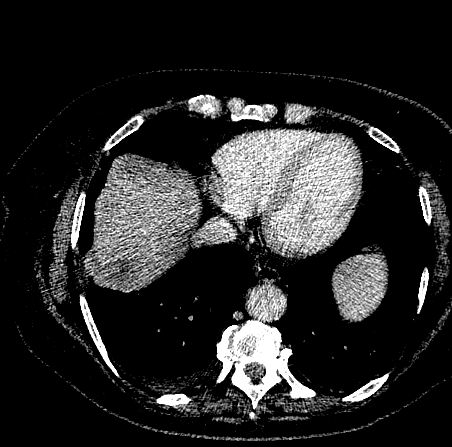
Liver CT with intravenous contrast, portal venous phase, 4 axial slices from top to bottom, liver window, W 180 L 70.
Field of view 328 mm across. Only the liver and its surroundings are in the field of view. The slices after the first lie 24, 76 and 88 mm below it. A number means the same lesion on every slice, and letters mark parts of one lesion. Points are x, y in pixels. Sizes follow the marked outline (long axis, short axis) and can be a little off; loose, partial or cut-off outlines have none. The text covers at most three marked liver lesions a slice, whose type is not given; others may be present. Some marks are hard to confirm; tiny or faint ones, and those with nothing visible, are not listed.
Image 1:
At least two marked liver lesions are seen on this slice. (1) Hypoattenuating lesion in the liver, subcapsular, at (150, 174). It is larger on the slices below. (2) Hypoattenuating lesion in the right lobe, at (127, 268). This slice passes near its upper end. Lesion 1 is hypoattenuating to the liver parenchyma by about 20 HU (65 versus 85 HU).
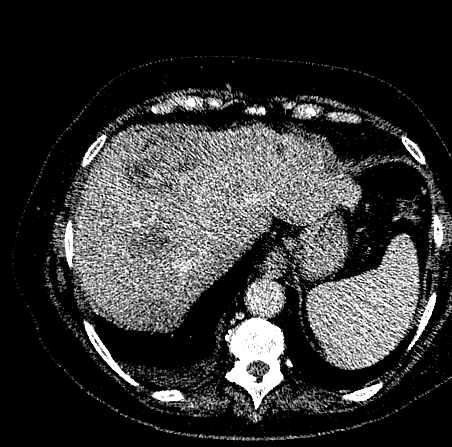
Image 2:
At least four marked liver lesions are seen on this slice. (1) Hypoattenuating mass lesion, 61 by 47 mm, in the liver, at (159, 158). (3) Hypoattenuating lesion mostly in the right hepatic lobe, at (153, 238). (4) 33 by 20 mm oval hypoattenuating mass lesion in the right liver lobe, posteriorly, at (151, 313). Lesion 1 measures about 65 HU against about 85 HU in the liver around it.
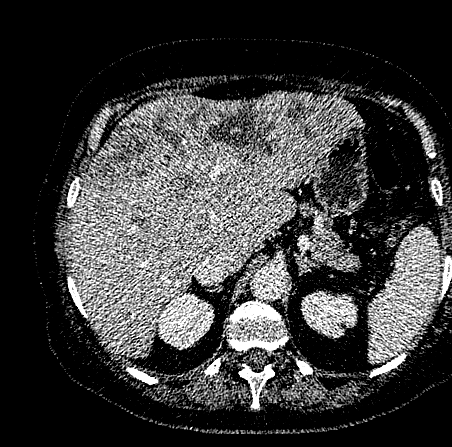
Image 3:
There are four marked areas on this slice; they are parts of three liver lesions. (5) Large hypoattenuating mass, in the liver, subcapsular, at (246, 127). (6) Hypoattenuating lesion in the liver, at (183, 183). (7a) 17 by 14 mm poorly enhancing, hypoattenuating part in the left hepatic lobe, at (296, 112). Lesion 5's attenuation is about 60 HU; the adjacent liver is about 85 HU. Its outline is notched, as when neighboring lesions touch.
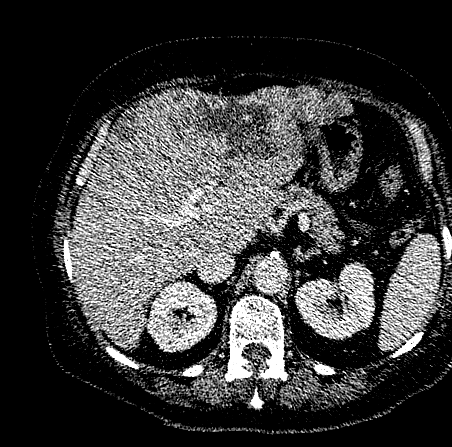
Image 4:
This slice shows at least three marked areas, which belong to at least two liver lesions. (5a) Large poorly enhancing, hypoattenuating part, mostly in the left hepatic lobe, at (241, 130). (5b) Mildly hypoattenuating part, mainly in the right lobe, at (113, 167). (7) Hypoattenuating lesion in the left liver lobe, at (295, 115). It is larger on the slices above. Part 5a measures about 45 HU against about 80 HU in the liver around it.
Impression: The scan holds more than 15 marked liver lesions in both lobes.